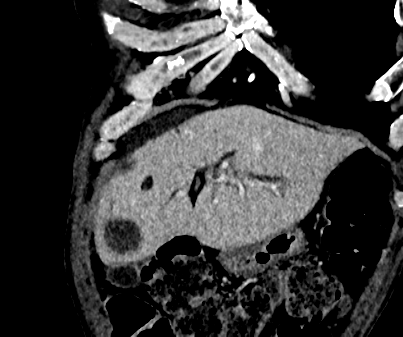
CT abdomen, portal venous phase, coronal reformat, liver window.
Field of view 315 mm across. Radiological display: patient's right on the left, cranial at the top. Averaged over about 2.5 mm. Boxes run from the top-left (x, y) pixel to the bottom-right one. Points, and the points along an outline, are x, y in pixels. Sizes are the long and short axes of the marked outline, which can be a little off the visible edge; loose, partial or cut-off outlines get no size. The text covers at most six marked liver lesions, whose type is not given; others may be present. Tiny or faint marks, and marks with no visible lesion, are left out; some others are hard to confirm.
Three marked liver lesions are seen on this plane. (1) Round hypoattenuating mass, 33 by 28 mm, mostly in the right hepatic lobe, within (104, 219) to (141, 254). (2) Hypoattenuating lesion in the liver, at (125, 164). This plane passes near its edge. (3) Hypoattenuating lesion, 12 by 9 mm, in the liver, within (141, 177) to (152, 190). Lesion 1's attenuation is about 30 HU; the adjacent liver is about 85 HU. It is well defined.